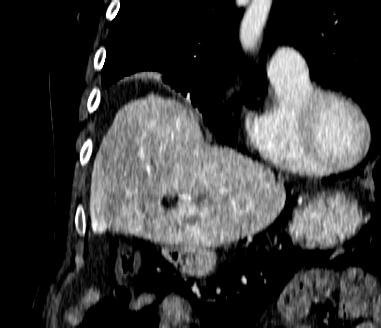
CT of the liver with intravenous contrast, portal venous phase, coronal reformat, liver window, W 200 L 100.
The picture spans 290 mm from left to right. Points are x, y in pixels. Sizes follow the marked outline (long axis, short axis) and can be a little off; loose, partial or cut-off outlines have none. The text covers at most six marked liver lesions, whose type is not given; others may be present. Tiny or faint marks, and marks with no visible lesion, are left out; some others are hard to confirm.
Description: A large lobulated faintly hypoattenuating lesion is seen mainly in the right lobe. It measures about 110 HU against about 120 HU in the liver around it. It may consist of adjoining lesions. It lies at (142, 151).
Impression: Large lobulated faintly hypoattenuating lesion mainly in the right lobe on this plane.